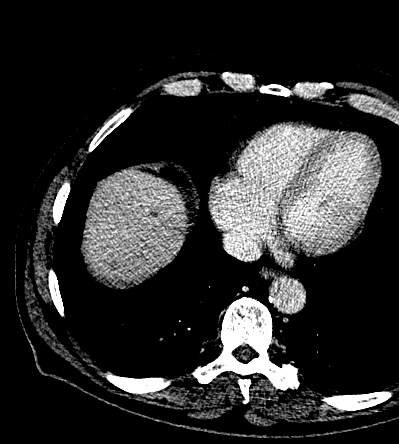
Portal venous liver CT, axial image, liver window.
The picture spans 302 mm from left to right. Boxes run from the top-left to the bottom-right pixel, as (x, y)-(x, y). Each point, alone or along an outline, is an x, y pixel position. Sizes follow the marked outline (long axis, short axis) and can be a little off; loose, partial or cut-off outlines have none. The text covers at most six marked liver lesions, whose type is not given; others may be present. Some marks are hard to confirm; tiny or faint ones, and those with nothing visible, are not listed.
Findings: Hypoattenuating lesion in the right liver lobe, about 6 by 4 mm. It is too small to characterize. It lies within (151, 211)-(157, 216).
Impression: Hypoattenuating lesion in the right liver lobe, up to 6 mm here.